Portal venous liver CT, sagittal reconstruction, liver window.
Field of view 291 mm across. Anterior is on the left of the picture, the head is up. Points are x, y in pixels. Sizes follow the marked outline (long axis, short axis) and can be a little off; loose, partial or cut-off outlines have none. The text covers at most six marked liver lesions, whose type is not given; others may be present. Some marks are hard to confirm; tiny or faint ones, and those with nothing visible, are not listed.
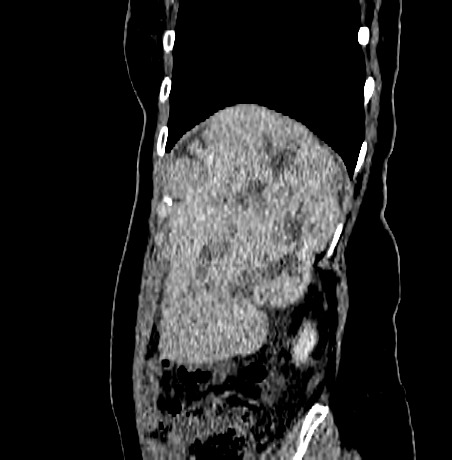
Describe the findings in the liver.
There are at least four marked areas on this plane; they are parts of at least two liver lesions. (1) Large hypoattenuating mass lesion, in the right lobe, at (292, 230). (2a) Lobulated hypoattenuating part, in the right lobe, at (255, 194). (2b) Lobulated hypoattenuating part in the right lobe, at (216, 249). (2c) Hypoattenuating, poorly enhancing part in the right lobe, at (280, 159).
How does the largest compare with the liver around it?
Lesion 1 is hypoattenuating to the liver parenchyma by about 40 HU (50 versus 90 HU). It is partially enhancing, ranging from about 25 to 90 HU. Its outline is notched, as when neighboring lesions touch.